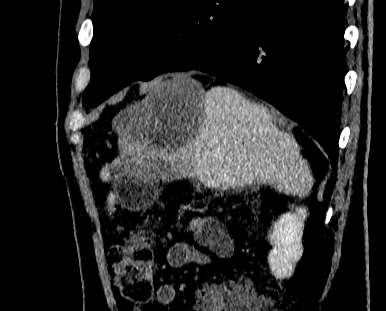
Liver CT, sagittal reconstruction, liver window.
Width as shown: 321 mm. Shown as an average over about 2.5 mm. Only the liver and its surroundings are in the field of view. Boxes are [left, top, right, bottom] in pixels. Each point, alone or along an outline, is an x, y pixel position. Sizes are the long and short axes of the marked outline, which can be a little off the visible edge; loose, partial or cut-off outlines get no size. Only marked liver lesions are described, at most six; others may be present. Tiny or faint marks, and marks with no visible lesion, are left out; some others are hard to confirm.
Description: A large hypoattenuating mass is seen in the right liver lobe, abutting the liver capsule. It measures about 35 HU against about 80 HU in the liver around it. Position: (151, 134).
Conclusion: Large hypoattenuating mass in the right liver lobe.